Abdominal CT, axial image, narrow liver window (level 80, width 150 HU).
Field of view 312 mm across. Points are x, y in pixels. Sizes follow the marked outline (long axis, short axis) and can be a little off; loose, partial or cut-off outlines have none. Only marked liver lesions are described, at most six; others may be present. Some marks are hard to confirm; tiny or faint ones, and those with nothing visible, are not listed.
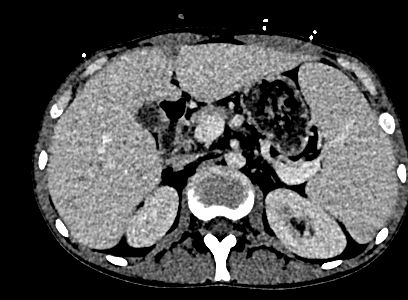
- Findings: Hypoattenuating focal lesion in the liver, about 11 by 9 mm.
- Appearance: It is hypoattenuating to the liver parenchyma by about 35 HU (60 versus 95 HU).
- Position: It lies at (172, 52).
- Impression: Hypoattenuating focal lesion, 1.1 cm, in the liver.